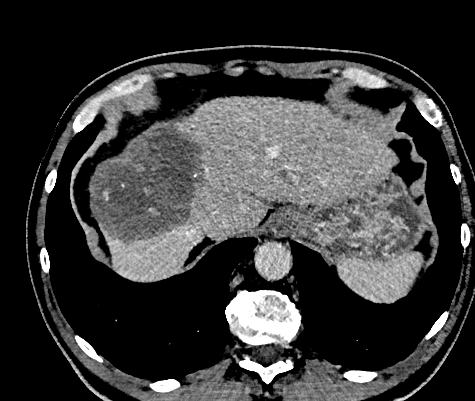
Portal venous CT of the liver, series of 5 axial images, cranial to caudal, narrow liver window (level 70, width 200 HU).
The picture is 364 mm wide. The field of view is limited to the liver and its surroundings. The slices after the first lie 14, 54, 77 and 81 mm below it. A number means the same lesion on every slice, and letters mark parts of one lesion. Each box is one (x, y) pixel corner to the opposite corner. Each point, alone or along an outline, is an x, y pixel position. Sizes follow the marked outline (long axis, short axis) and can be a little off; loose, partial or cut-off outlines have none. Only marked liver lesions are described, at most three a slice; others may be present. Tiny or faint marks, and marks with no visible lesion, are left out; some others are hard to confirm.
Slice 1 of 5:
At least two marked liver lesions are seen on this slice. (1) Oval hypoattenuating, poorly enhancing lesion, 99 by 71 mm, mainly in the right lobe, subcapsular, within (91, 126) to (203, 243). (2) Hypoattenuating lesion, in the left hepatic lobe, at (283, 173). Lesion 1 measures about 45 HU against about 90 HU in the liver around it.
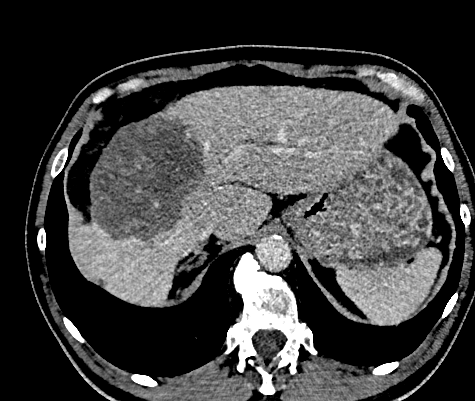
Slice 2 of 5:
(1) An oval poorly enhancing, hypoattenuating mass is seen mostly in the right hepatic lobe, abutting the liver capsule; it measures about 104 by 75 mm on this slice. It measures about 40 HU against about 90 HU in the liver around it. Position: (91, 117) to (203, 240).
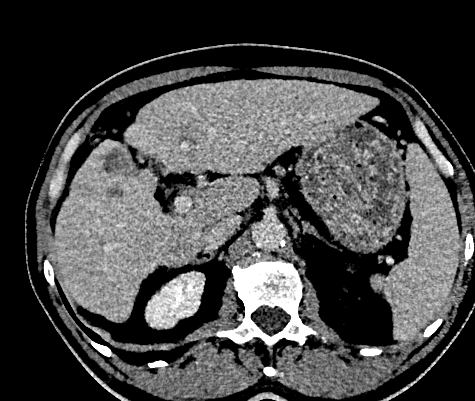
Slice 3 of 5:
This slice shows two marked areas that join into one lesion outside it. (1a) Poorly enhancing, hypoattenuating part, in the right lobe, at (116, 160). It is larger on the slices above. (1b) Hypoattenuating, poorly enhancing part in the right lobe, at (115, 192). It is larger on the slices above. Part 1a measures about 55 HU against about 90 HU in the liver around it.
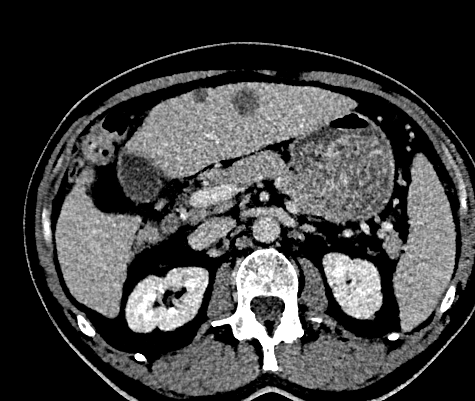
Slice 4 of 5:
This slice shows two marked liver lesions. (3) Rounded poorly enhancing, hypoattenuating lesion, 22 by 21 mm, in the left hepatic lobe, within (232, 87) to (258, 115). (4) 11 by 10 mm hypoattenuating lesion in the liver, subcapsular, within (194, 90) to (207, 102). Lesion 3 is hypoattenuating to the liver parenchyma by about 50 HU (40 versus 90 HU).
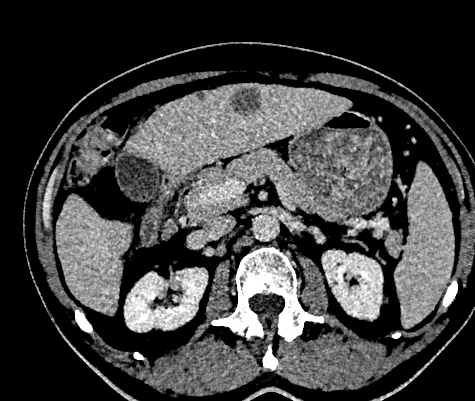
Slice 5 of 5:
Two marked liver lesions are seen on this slice. (3) 24 by 22 mm poorly enhancing, hypoattenuating focal lesion in the left hepatic lobe, within (231, 87) to (260, 115). (4) 7 mm hypoattenuating focal lesion in the left hepatic lobe, abutting the liver capsule, within (196, 92) to (204, 99). Lesion 3's attenuation is about 40 HU; the adjacent liver is about 90 HU.
Impression: These slices show four marked liver lesions in both lobes.